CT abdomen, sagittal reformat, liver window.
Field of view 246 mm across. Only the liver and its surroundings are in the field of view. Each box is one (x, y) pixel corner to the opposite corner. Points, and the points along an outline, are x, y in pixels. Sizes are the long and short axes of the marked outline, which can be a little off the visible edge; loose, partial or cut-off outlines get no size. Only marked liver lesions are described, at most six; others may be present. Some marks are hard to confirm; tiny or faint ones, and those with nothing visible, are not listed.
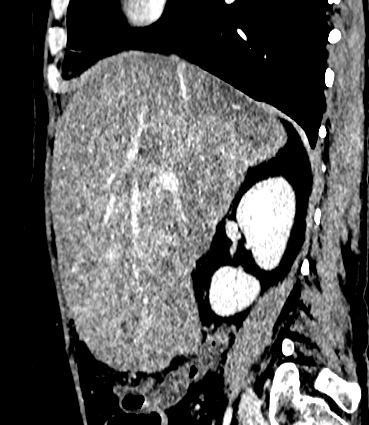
On this image: This plane shows at least five marked liver lesions. (1) Heterogeneous mass lesion, in the liver, at (202, 199). Only its margin lies in this plane. (2) Hypoattenuating focal lesion in the liver, at (152, 155). Only its margin lies in this plane. (3) Lobulated hypoattenuating focal lesion in the liver, at (256, 116). (4) Faintly hypoattenuating lesion in the liver, at (129, 327). (5) Hypoattenuating lesion in the liver, at (164, 265). Lesion 1's outline is notched, as when neighboring lesions touch.
Summary: Multiple liver lesions.